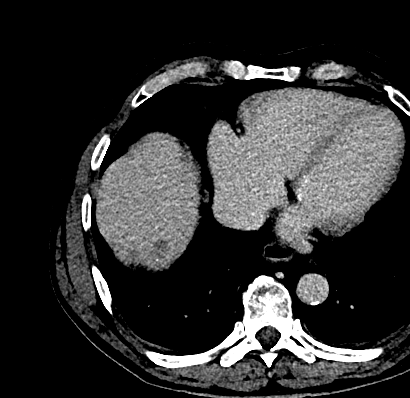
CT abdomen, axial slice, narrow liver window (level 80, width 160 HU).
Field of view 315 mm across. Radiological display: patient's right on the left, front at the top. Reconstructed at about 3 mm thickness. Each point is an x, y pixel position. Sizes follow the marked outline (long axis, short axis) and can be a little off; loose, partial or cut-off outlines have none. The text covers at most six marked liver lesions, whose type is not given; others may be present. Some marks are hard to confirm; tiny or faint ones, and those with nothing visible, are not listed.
On this image: This slice shows a hypoattenuating lesion in the right liver lobe, about 0.9 cm. Location on the image: (161, 245).
Conclusion: Hypoattenuating lesion in the right liver lobe, up to 9 mm here.